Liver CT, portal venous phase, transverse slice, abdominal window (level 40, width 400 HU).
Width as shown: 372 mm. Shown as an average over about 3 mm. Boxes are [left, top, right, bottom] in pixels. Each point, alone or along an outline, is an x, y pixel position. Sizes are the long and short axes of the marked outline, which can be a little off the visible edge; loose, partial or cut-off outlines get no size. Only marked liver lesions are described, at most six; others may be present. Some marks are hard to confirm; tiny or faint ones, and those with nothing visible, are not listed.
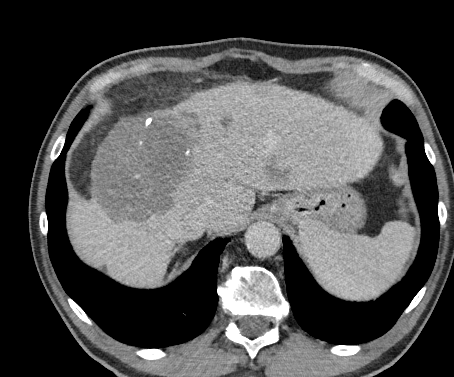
Description: Four marked liver lesions are seen on this slice. (1) Hypoattenuating lesion, 11.1 x 7.3 cm, mostly in the right hepatic lobe, abutting the liver capsule, within [92, 112, 200, 222]. (2) 2.5 x 2.0 cm poorly enhancing, hypoattenuating lesion in the left hepatic lobe, within [265, 157, 290, 185]. (3) Hypoattenuating lesion, in the left lobe, at (262, 90). This slice passes near its upper end. (4) Hypoattenuating lesion, 1.0 x 0.8 cm, in the left lobe, within [220, 117, 231, 126]. Lesion 1 is hypoattenuating to the liver parenchyma by about 50 HU (50 versus 100 HU). A markedly hyperattenuating focus of over 500 HU lies within it at (150, 119).
Conclusion: Multiple liver lesions in both lobes, up to 11.1 cm here. All are hypoattenuating to the liver.